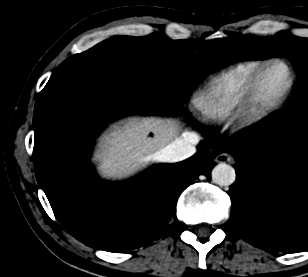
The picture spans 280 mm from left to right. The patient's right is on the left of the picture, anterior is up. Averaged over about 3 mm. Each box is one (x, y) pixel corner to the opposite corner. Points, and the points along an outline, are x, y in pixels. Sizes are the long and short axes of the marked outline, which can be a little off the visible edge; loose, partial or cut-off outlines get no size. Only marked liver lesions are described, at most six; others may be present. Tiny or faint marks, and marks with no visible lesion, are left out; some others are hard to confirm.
Portal venous CT of the liver, transverse slice, liver window, W 200 L 100.
On this image: There is a hypoattenuating lesion in the liver, measuring about 6 mm. It is too small to characterize. Its bounding box is (148, 132) to (153, 137).
Summary: Hypoattenuating lesion, 6 mm, in the liver.